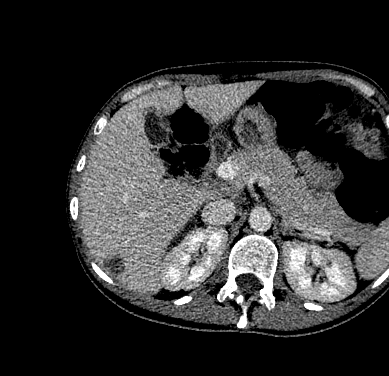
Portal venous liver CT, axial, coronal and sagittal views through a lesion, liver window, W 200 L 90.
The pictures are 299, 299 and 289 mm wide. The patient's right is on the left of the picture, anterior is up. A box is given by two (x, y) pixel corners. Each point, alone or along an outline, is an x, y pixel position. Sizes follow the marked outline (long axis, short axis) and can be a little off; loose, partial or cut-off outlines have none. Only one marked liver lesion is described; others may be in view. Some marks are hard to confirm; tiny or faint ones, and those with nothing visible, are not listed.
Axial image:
Round poorly enhancing, hypoattenuating lesion in the right hepatic lobe, toward the back, about 1.7 x 1.5 cm. It measures about 45 HU against about 100 HU in the liver around it. Its outline runs through (112, 256) (119, 256) (123, 260) (124, 269) (116, 275) (110, 275) (106, 273) (103, 269) (104, 261).
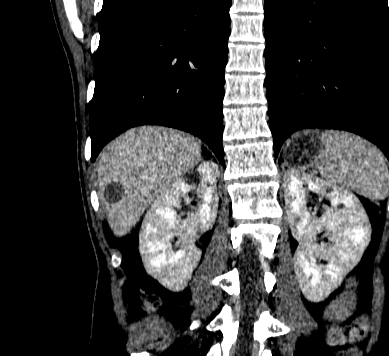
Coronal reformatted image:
1.8 x 1.6 cm. Its outline runs through (110, 181) (120, 182) (123, 186) (124, 191) (122, 197) (116, 202) (109, 202) (103, 197) (103, 190).
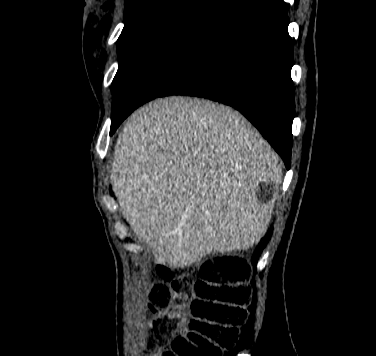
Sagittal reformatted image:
1.8 x 1.5 cm. Its outline runs through (261, 181) (272, 182) (275, 186) (275, 192) (268, 202) (261, 202) (256, 196) (256, 189) (259, 182).
Summary: The lesion spans 17 mm transverse, 15 mm anteroposterior and 17 mm craniocaudal, volume about 2.4 mL.